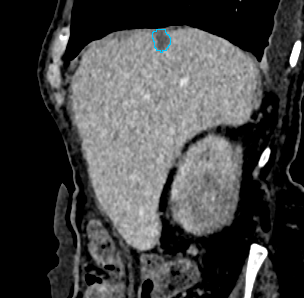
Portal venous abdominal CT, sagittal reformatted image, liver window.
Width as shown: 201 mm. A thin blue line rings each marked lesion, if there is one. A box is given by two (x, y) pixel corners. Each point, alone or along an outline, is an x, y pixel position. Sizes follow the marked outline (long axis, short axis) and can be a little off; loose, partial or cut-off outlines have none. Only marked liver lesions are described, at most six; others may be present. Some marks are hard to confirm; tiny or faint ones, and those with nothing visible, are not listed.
This plane shows an oval poorly enhancing, hypoattenuating focal lesion in the right hepatic lobe, subcapsular, about 14 x 10 mm. It measures about 50 HU against about 100 HU in the liver around it.